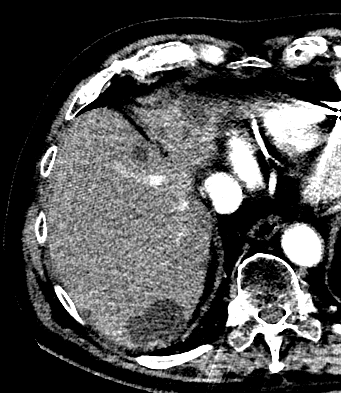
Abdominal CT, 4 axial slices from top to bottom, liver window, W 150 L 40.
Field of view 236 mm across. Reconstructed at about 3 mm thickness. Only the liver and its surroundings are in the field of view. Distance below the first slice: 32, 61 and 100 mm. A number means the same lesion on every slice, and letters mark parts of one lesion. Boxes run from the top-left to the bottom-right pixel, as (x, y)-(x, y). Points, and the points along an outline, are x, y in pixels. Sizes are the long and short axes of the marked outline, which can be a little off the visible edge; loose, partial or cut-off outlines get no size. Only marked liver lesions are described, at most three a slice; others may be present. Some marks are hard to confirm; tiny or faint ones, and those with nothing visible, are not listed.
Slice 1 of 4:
This slice shows three marked liver lesions. (1) Hypoattenuating lesion, 41 x 28 mm, in the right liver lobe, toward the back, within (126, 299)-(181, 344). (2) Hypoattenuating focal lesion, in the liver, abutting the liver capsule, at (195, 111). It is larger on the slices below. (3) 12 x 12 mm rounded hypoattenuating lesion in the right lobe, within (132, 146)-(148, 161). Lesion 1 measures about 10 HU against about 45 HU in the liver around it.
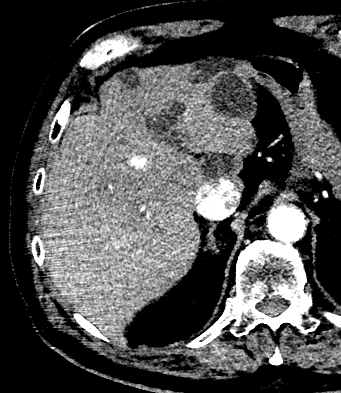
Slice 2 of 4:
There are four marked areas on this slice; they are parts of three liver lesions. (2a) Lobulated hypoattenuating part, 52 x 31 mm overall, mainly in the left lobe, within (195, 56)-(254, 117). (4) 25 x 18 mm oval hypoattenuating focal lesion in the liver, within (201, 153)-(236, 178). (2b) Hypoattenuating part in the liver, at (173, 112). Part 2a measures about 5 HU against about 45 HU in the liver around it. Its outline is notched, as when neighboring lesions touch.
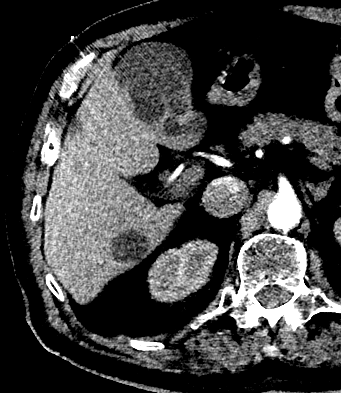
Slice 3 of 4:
This slice shows three marked liver lesions. (2) Lobulated hypoattenuating lesion in the liver, 78 x 58 mm overall, within (112, 41)-(205, 135). (5) Round hypoattenuating lesion, in the right liver lobe, subcapsular, at (128, 246). It is larger on the slices below. (6) 11 x 9 mm round hypoattenuating lesion in the right lobe, anteriorly, abutting the liver capsule, within (69, 119)-(81, 133). Lesion 2's attenuation is about 10 HU; the adjacent liver is about 45 HU. It may consist of adjoining lesions.
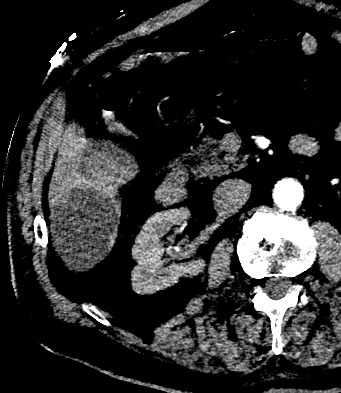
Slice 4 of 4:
(5) This slice shows a hypoattenuating lesion in the right liver lobe, about 59 x 47 mm. It is hypoattenuating to the liver parenchyma by about 30 HU (15 versus 45 HU). It lies within (52, 186)-(119, 270).
Conclusion: Seven marked liver lesions are seen on these slices in both lobes.